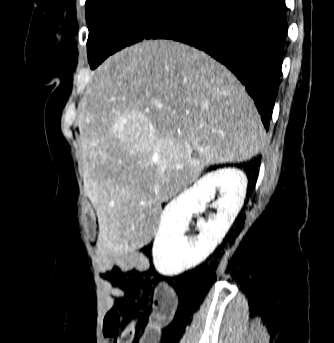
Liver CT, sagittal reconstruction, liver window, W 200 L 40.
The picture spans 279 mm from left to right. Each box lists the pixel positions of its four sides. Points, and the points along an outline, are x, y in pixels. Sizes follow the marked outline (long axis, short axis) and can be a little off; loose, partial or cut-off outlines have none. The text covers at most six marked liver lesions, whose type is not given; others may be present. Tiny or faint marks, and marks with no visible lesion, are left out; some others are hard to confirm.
Description: At least two marked liver lesions are seen on this plane. (1) Lesion, in the right lobe, at (134, 129). (2) Hypoattenuating focal lesion, 8 x 6 mm, in the right liver lobe, outline (193, 151) (197, 151) (199, 157) (192, 157) (191, 154). Lesion 2 is too small to characterize.
IMPRESSION: Multiple liver lesions in the right lobe.